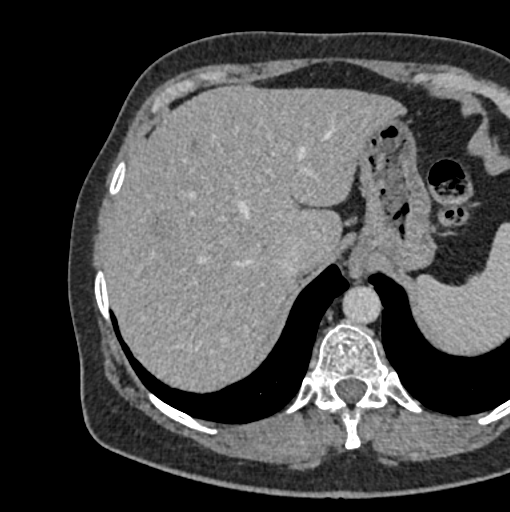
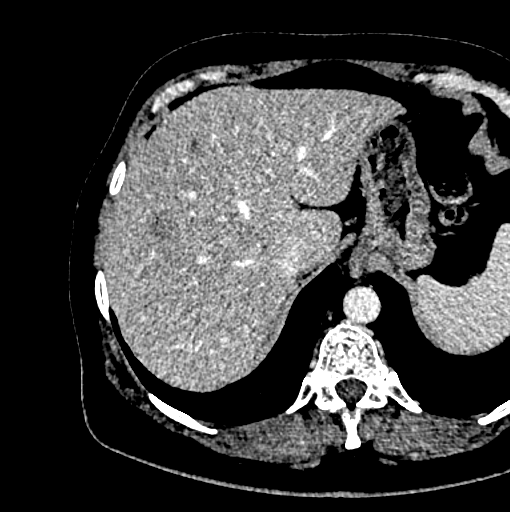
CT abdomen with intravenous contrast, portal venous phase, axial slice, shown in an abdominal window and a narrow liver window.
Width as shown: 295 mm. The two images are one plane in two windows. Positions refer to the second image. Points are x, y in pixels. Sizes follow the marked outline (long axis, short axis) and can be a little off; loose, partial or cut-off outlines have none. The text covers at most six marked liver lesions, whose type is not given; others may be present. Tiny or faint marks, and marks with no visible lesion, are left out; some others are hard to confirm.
Findings: Two marked liver lesions are seen on this slice. (1) Rounded hypoattenuating lesion, 18 by 16 mm, in the right lobe, at (161, 226). (2) Hypoattenuating focal lesion, 7 by 5 mm, in the liver, at (194, 145). At this size, lesion 2 is too small to characterize. Lesion 1 is hypoattenuating to the liver parenchyma by about 20 HU (55 versus 75 HU).
Impression: Multiple liver lesions, up to 1.8 cm here.